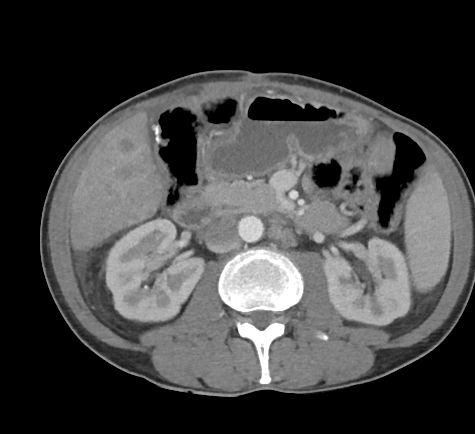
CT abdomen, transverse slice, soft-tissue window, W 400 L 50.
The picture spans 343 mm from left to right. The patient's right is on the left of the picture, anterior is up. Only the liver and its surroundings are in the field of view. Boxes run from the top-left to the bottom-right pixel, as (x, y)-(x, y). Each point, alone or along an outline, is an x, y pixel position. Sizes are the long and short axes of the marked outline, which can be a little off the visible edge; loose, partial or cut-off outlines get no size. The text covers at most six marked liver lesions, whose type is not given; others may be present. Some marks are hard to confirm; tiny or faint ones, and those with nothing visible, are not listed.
FINDINGS: Two marked liver lesions are seen on this slice. (1) 1.4 x 1.0 cm oval hypoattenuating lesion in the right liver lobe, within (118, 165)-(136, 178). (2) Rounded hypoattenuating lesion, 1.2 x 1.0 cm, in the right lobe, within (119, 139)-(134, 152). Lesion 1's attenuation is about 60 HU; the adjacent liver is about 80 HU.
Summary: Multiple liver lesions in the right lobe, up to 1.4 cm here.